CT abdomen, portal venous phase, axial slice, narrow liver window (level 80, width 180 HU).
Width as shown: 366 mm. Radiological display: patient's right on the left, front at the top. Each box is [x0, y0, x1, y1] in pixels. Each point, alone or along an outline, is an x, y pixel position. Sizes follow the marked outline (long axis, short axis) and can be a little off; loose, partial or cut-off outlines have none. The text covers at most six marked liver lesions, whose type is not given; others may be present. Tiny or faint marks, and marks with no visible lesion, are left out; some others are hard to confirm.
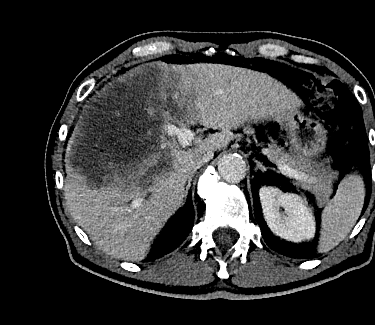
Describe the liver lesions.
Hypoattenuating, poorly enhancing mass lesion mostly in the right hepatic lobe, about 142 x 106 mm.
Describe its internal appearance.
It is hypoattenuating to the liver parenchyma by about 55 HU (35 versus 90 HU).
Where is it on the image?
Its edge follows 152,64 161,64 177,72 182,87 195,93 196,112 190,122 176,124 166,119 162,126 161,146 171,150 172,170 159,177 148,193 139,190 126,192 116,186 88,186 84,178 73,171 68,159 86,108 114,82.